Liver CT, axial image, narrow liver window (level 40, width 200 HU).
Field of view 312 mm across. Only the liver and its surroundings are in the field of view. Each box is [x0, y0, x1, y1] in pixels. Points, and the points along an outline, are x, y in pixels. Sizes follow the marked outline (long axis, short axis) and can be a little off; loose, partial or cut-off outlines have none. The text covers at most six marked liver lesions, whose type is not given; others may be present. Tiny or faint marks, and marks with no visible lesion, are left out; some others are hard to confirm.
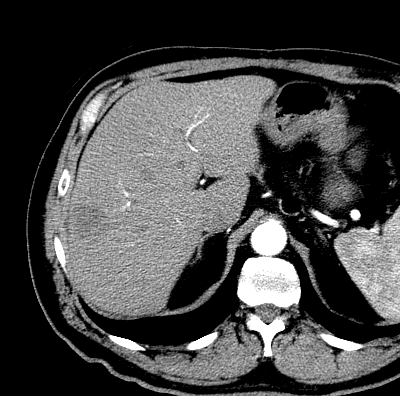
There is a round slightly hypoattenuating mass in the right hepatic lobe, measuring about 31 x 28 mm. It is hypoattenuating to the liver parenchyma by about 15 HU (45 versus 60 HU). It lies within [70, 205, 108, 239].